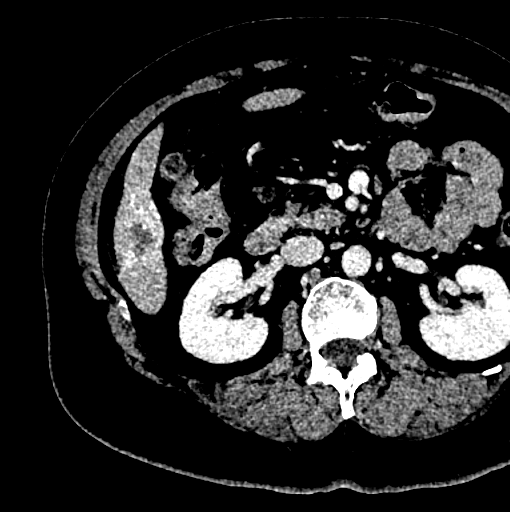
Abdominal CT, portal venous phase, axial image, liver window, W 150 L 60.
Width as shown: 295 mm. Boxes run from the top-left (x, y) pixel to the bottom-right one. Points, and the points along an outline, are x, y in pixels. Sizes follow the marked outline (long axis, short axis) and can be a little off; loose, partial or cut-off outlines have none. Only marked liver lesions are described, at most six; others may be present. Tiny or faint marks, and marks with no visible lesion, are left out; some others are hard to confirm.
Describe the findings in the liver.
There is a poorly enhancing, hypoattenuating lesion in the right hepatic lobe, measuring about 19 x 12 mm.
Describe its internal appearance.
Its attenuation is about 40 HU; the adjacent liver is about 90 HU.
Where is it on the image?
Its edge follows 136,223 140,223 147,229 154,239 153,243 141,254 134,251 131,228.